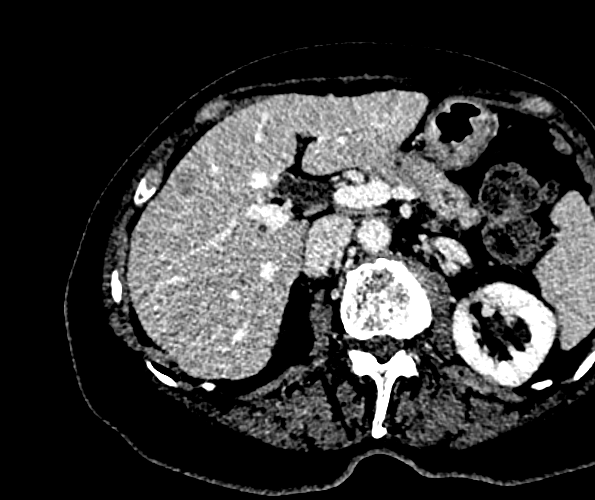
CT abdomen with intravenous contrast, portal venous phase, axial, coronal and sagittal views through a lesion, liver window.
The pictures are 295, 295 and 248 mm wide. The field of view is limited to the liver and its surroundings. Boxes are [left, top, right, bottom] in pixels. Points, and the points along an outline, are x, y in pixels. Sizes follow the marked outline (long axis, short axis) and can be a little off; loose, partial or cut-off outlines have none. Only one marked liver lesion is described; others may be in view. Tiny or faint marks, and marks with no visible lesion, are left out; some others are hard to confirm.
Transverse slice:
There is a round hypoattenuating lesion in the right liver lobe, measuring about 13 x 11 mm. It measures about 100 HU against about 125 HU in the liver around it. Position: [174, 170, 195, 194].
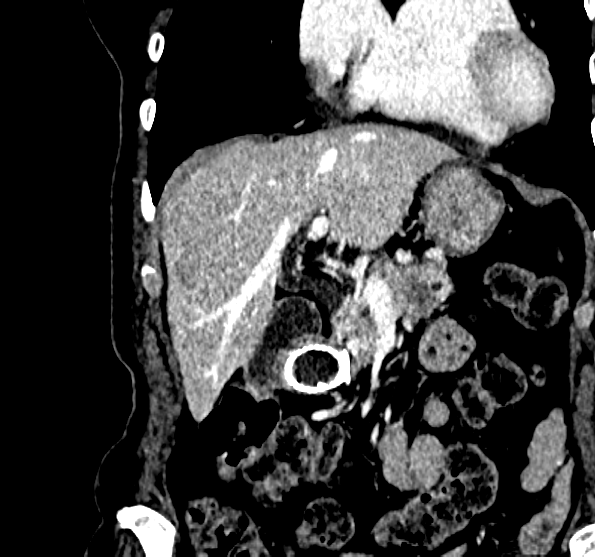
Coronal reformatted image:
Location on the image: (185, 275).
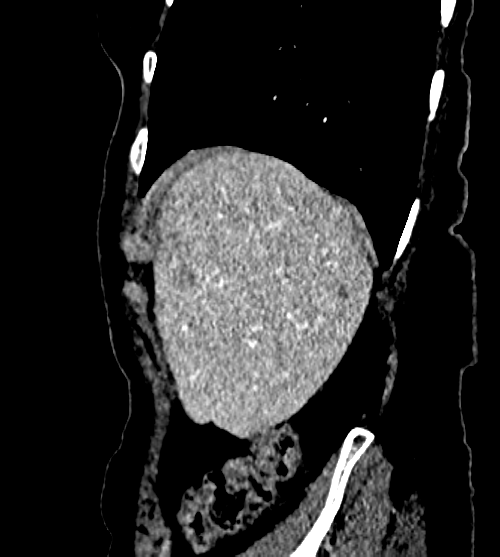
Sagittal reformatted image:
Position: (182, 274).
Impression: Round hypoattenuating lesion in the right liver lobe.